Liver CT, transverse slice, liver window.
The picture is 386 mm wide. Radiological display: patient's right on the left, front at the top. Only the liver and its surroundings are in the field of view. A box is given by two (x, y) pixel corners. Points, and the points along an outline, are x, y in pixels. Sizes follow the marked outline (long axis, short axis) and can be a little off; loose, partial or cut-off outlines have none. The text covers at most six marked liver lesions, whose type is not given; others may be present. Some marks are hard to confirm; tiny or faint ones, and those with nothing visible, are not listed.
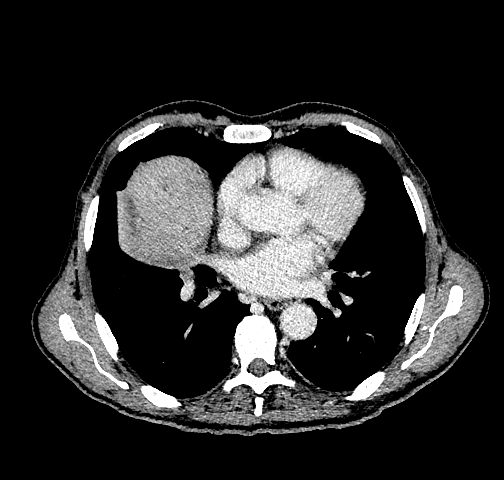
There is a slightly hypoattenuating lesion in the liver. It is hypoattenuating to the liver parenchyma by about 15 HU (55 versus 70 HU). Location on the image: (167, 186).